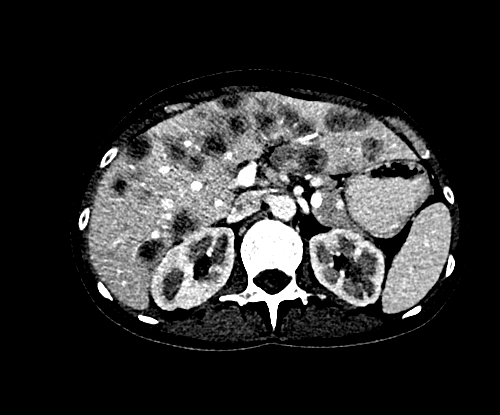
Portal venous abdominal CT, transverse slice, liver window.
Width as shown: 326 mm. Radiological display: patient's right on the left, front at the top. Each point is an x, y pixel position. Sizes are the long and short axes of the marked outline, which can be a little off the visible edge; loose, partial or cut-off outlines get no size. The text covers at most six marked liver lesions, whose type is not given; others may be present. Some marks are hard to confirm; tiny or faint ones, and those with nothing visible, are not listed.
On this image: This slice shows seven marked areas, which belong to five liver lesions. (1) Large hypoattenuating mass in the liver, at (272, 123). (2a) Hypoattenuating part, 3.1 x 1.5 cm, in the left hepatic lobe, at (336, 121). (3) Rounded hypoattenuating lesion, 2.0 x 1.8 cm, in the right hepatic lobe, at (182, 225). (4a) Rounded poorly enhancing, hypoattenuating part in the right lobe, toward the front, at (137, 149). It is larger on the slices below. (5) Poorly enhancing, hypoattenuating lesion, in the right lobe, at (150, 252). This slice passes near its lower end. (2b) Rounded hypoattenuating part, 1.6 x 1.4 cm, in the left liver lobe, at (371, 148). Lesion 1 measures about 100 HU against about 145 HU in the liver around it. It shows heterogeneous contrast enhancement, from about 50 to 145 HU. It could be a cluster of lesions or two adjacent lesions that have merged.
Impression: Multiple liver lesions in both lobes. All are hypoattenuating to the liver.